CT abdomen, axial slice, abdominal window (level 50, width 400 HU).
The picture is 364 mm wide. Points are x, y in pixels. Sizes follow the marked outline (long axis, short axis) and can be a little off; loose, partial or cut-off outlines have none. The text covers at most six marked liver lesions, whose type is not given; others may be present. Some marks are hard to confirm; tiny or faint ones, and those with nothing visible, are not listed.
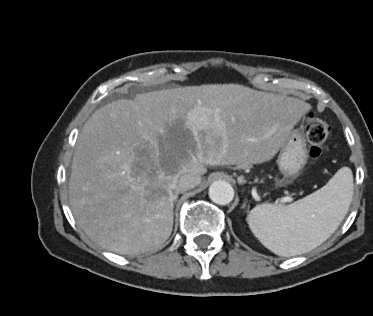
FINDINGS: This slice shows a heterogeneous mass in the liver, about 107 by 62 mm overall. Its attenuation is heterogeneous, from about 30 to 115 HU. Its outline is notched, as when neighboring lesions touch.
Conclusion: Heterogeneous mass in the liver, up to 10.7 cm here.